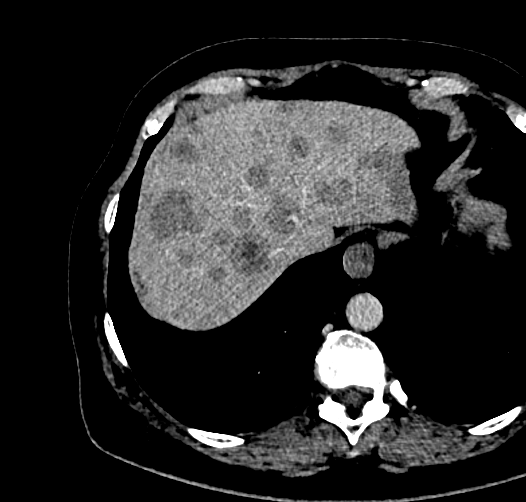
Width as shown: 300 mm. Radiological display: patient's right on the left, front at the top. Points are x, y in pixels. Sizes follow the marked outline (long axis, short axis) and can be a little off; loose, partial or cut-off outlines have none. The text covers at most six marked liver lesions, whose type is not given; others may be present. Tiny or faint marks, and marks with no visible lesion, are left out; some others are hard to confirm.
Liver CT, portal venous phase, axial image, liver window, W 160 L 70.
There are at least nine marked areas on this slice; they are parts of at least six liver lesions. (1a) Hypoattenuating part, mostly in the right hepatic lobe, at (247, 252). (2a) 35 by 32 mm rounded hypoattenuating part in the right liver lobe, at (172, 213). (1b) Faintly hypoattenuating part, in the liver, at (262, 176). (1c) Faintly hypoattenuating part in the liver, at (278, 220). (3) 23 by 15 mm oval mildly hypoattenuating focal lesion in the left liver lobe, at (334, 192). (2b) Hypoattenuating part, mainly in the right lobe, at (185, 151). Part 1a's attenuation is about 60 HU; the adjacent liver is about 80 HU. Its outline is notched, as when neighboring lesions touch.